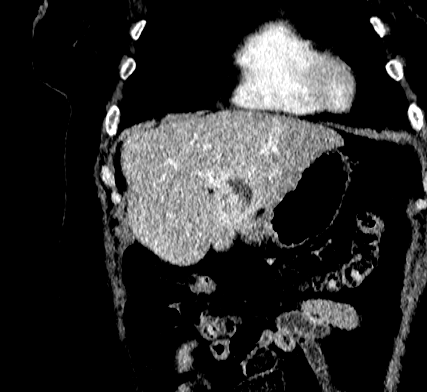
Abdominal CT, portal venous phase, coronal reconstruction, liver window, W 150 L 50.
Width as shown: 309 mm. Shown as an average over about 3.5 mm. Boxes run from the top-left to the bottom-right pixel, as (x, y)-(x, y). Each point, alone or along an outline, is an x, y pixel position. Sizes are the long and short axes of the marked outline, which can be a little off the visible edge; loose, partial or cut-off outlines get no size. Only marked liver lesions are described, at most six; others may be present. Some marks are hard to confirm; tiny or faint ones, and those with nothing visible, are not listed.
{"findings": "There is a hypoattenuating focal lesion in the left lobe.", "appearance": "It measures about 50 HU against about 80 HU in the liver around it. It is partially enhancing, ranging from about 15 to 95 HU.", "position": "(238, 194).", "impression": "Hypoattenuating focal lesion in the left lobe."}